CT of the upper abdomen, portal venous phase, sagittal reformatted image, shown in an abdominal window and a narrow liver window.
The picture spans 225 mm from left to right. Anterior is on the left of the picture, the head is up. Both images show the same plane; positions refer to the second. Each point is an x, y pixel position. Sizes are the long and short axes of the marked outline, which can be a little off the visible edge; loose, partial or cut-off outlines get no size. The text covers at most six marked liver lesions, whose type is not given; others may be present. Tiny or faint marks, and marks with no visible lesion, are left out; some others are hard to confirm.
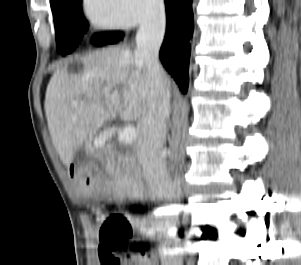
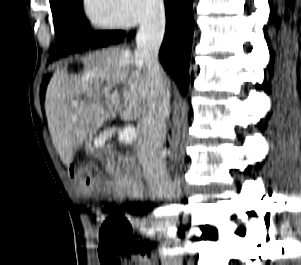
- Findings: Rounded hypoattenuating lesion in the left lobe, about 14 by 12 mm.
- Appearance: Its attenuation is about 10 HU; the adjacent liver is about 105 HU.
- Position: (75, 66).
- Impression: Rounded hypoattenuating lesion in the left lobe, up to 1.4 cm here.